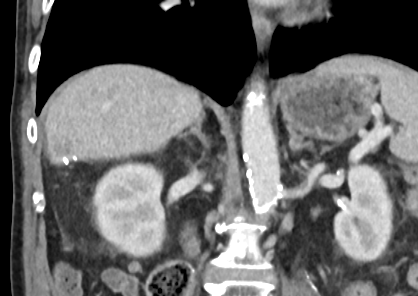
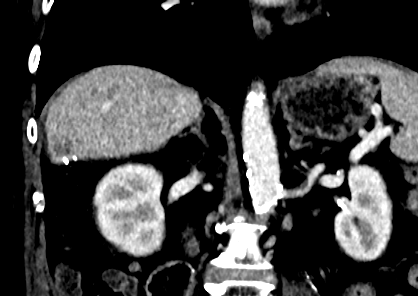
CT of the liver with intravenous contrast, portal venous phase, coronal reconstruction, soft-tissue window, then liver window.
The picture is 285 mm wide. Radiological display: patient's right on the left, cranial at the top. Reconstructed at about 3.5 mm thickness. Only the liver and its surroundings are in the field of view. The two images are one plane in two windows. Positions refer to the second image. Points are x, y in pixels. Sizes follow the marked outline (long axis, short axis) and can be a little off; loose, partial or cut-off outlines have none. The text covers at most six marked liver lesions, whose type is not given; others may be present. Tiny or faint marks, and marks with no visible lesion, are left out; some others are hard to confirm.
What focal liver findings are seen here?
A round hypoattenuating focal lesion is seen in the right hepatic lobe; it measures about 1.3 x 1.1 cm on this plane.
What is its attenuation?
Its attenuation is about 85 HU; the adjacent liver is about 115 HU.
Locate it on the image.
It lies at (61, 149).